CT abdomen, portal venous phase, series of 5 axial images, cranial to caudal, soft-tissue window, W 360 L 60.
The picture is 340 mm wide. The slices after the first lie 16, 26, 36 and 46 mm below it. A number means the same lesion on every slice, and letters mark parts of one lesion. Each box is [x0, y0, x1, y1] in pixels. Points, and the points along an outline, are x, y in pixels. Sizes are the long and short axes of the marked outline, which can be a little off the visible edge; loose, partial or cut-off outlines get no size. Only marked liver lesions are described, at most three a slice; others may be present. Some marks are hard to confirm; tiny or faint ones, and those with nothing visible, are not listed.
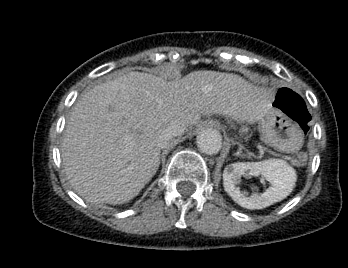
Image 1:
This slice shows two marked liver lesions. (1) Hypoattenuating focal lesion, in the right liver lobe, at (138, 132). This slice passes near its upper end. (2) Hypoattenuating lesion in the right liver lobe, at (111, 108). This slice passes near its upper end. Lesion 1 measures about 70 HU against about 90 HU in the liver around it.
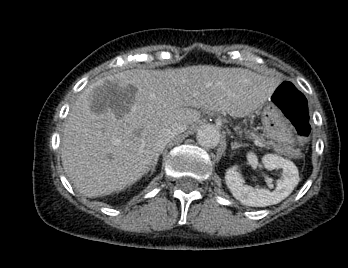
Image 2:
This slice shows three marked liver lesions. (2) Hypoattenuating, poorly enhancing lesion, 5.0 x 4.1 cm, mostly in the right hepatic lobe, within [89, 80, 137, 118]. (1) Poorly enhancing, hypoattenuating focal lesion, in the right lobe, at (138, 133). It is larger on the slices above. (3) 0.7 cm hypoattenuating lesion in the right lobe, within [107, 154, 112, 160]. Lesion 3 is too small to characterize. Lesion 2 measures about 40 HU against about 90 HU in the liver around it.
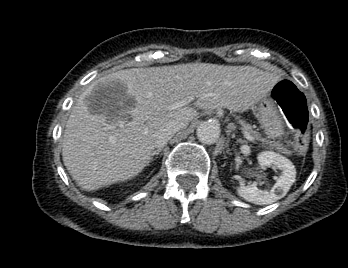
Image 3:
(2) A poorly enhancing, hypoattenuating lesion is seen mainly in the right lobe; it measures about 5.2 x 4.2 cm on this slice. It is hypoattenuating to the liver parenchyma by about 55 HU (40 versus 95 HU). Location on the image: [84, 79, 136, 123].
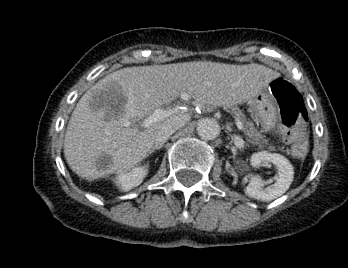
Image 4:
Three focal liver lesions are marked on this slice. (2) Round hypoattenuating, poorly enhancing mass, 4.1 x 3.9 cm, mainly in the right lobe, within [88, 81, 127, 121]. (4) 2.0 x 1.7 cm rounded hypoattenuating, poorly enhancing lesion in the right liver lobe, within [94, 153, 112, 170]. (5) Mildly hypoattenuating lesion, in the left liver lobe, at (263, 79). Lesion 2's attenuation is about 50 HU; the adjacent liver is about 95 HU.
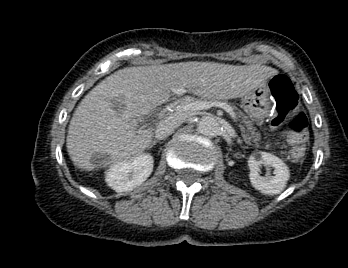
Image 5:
Two focal liver lesions are marked on this slice. (4) Hypoattenuating, poorly enhancing lesion, 2.3 x 1.7 cm, in the right liver lobe, abutting the liver capsule, within [89, 152, 112, 168]. (2) Round hypoattenuating, poorly enhancing lesion, in the right hepatic lobe, at (117, 104). It is larger on the slices above. Lesion 4's attenuation is about 40 HU; the adjacent liver is about 95 HU.
Impression: The scan holds five marked liver lesions in both lobes. The largest has a longest axial diameter of 52 mm over all slices, spans 49 mm from top to bottom and holds about 48 mL.